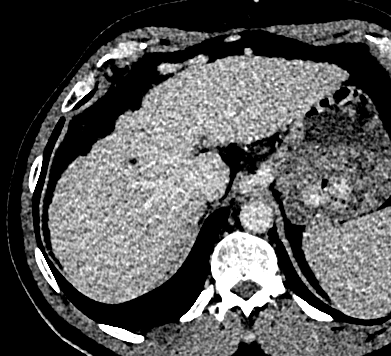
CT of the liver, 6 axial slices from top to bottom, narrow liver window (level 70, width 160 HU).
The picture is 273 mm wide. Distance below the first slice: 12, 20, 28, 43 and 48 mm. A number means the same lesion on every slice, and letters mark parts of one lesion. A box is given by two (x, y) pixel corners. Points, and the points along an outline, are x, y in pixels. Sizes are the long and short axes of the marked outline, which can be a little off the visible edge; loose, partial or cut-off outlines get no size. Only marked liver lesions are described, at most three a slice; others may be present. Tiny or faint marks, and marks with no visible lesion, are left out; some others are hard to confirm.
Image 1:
(1) There is a hypoattenuating lesion in the right hepatic lobe, measuring about 0.8 cm. It is too small to characterize. Position: (129, 157)-(138, 166).
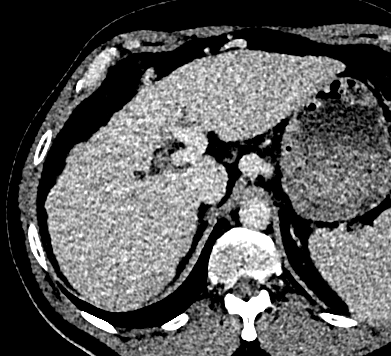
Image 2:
(2) A hypoattenuating lesion is seen in the right liver lobe; it measures about 0.8 x 0.6 cm on this slice. It is too small to characterize. Location on the image: (134, 171)-(145, 179).
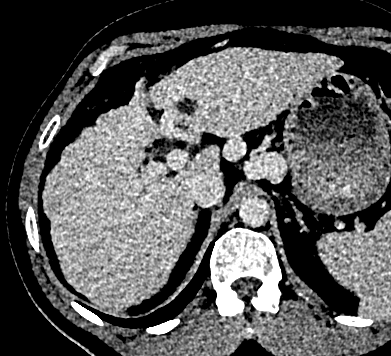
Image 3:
(3) There is a hypoattenuating lesion in the liver, measuring about 1.5 x 1.2 cm. Its attenuation is about 10 HU; the adjacent liver is about 100 HU. Its margin is well defined. Location on the image: (176, 98)-(197, 114).
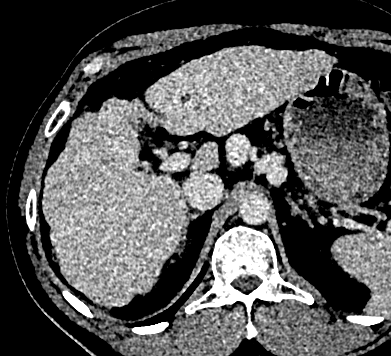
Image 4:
(3) A hypoattenuating lesion is seen in the liver. This slice passes near its lower end. Position: (185, 98).
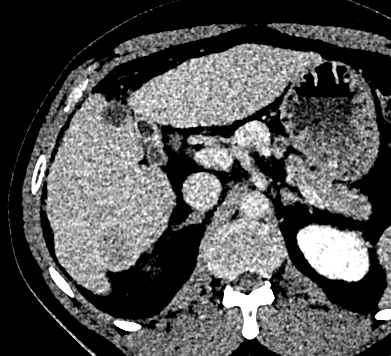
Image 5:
Two marked liver lesions are seen on this slice. (4) Round heterogeneous lesion, 3.0 x 2.9 cm, in the right liver lobe, posteriorly, within (96, 226)-(134, 266). (5) 1.9 x 1.8 cm rounded hypoattenuating lesion in the right hepatic lobe, toward the front, subcapsular, within (101, 102)-(127, 126).
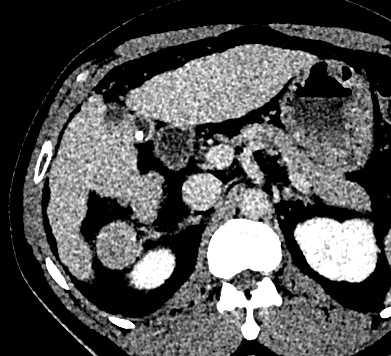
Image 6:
This slice shows two marked liver lesions. (4) Slightly hypoattenuating mass, 3.4 x 3.0 cm, in the right liver lobe, posteriorly, within (96, 221)-(136, 267). (5) 1.7 x 1.5 cm hypoattenuating lesion in the right hepatic lobe, anteriorly, subcapsular, within (104, 105)-(125, 125). Lesion 4's attenuation is about 80 HU; the adjacent liver is about 95 HU.
IMPRESSION: Five liver lesions are marked in the scan. The largest has a longest axial diameter of 34 mm over all slices, spans 22 mm from top to bottom and holds about 11 mL.